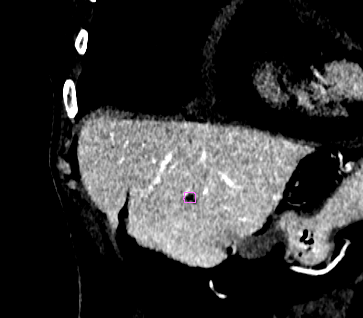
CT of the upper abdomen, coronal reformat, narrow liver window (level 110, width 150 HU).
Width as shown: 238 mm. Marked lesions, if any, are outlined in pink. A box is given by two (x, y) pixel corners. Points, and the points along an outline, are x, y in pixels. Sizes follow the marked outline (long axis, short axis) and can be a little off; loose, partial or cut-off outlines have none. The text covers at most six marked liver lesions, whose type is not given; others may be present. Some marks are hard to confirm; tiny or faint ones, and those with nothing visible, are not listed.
- Findings: There is a hypoattenuating lesion in the liver, measuring about 0.8 cm.
- Impression: Hypoattenuating lesion, 8 mm, in the liver.